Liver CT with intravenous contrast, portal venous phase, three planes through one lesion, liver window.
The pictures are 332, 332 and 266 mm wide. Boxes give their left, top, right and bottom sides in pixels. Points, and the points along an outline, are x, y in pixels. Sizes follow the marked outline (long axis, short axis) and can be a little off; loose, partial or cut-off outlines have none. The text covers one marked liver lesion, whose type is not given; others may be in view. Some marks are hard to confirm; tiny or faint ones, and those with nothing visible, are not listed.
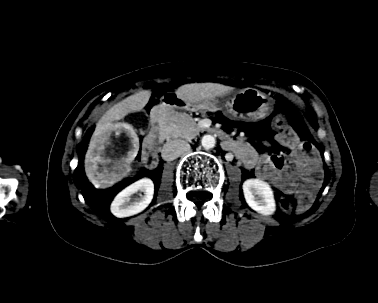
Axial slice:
Ovoid hypoattenuating mass lesion in the right lobe, about 49 x 38 mm. It measures about 80 HU against about 110 HU in the liver around it. It enhances only in part, measuring from about 25 to 115 HU. Outline: (111, 124) (124, 124) (128, 126) (137, 136) (138, 139) (138, 148) (136, 152) (127, 162) (127, 168) (125, 172) (117, 178) (107, 177) (97, 171) (96, 169) (97, 168) (97, 157) (94, 152) (95, 141) (98, 135) (105, 127).
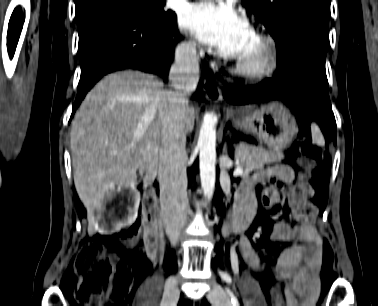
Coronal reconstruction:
50 x 33 mm. Its edge follows (116, 185) (117, 187) (132, 187) (133, 193) (135, 194) (134, 204) (137, 208) (135, 216) (132, 217) (130, 225) (121, 225) (119, 229) (115, 230) (115, 234) (100, 234) (100, 230) (96, 229) (94, 210) (97, 210) (98, 205) (102, 204) (106, 193) (106, 187) (115, 187).
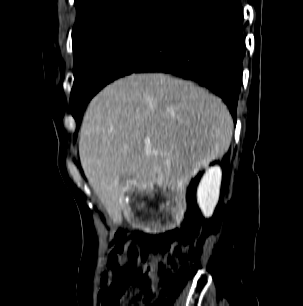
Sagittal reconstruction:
Position: (150, 208).
Summary: Ovoid hypoattenuating mass lesion in the right lobe.